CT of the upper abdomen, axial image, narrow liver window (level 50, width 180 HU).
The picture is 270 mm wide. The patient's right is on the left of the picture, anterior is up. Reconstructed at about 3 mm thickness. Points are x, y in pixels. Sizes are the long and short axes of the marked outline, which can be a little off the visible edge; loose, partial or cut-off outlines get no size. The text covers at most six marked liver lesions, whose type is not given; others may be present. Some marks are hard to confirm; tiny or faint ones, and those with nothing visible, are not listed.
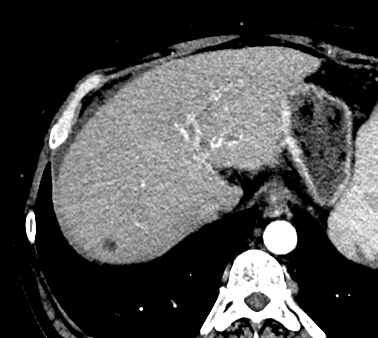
FINDINGS: This slice shows a hypoattenuating lesion in the right liver lobe, toward the back, about 11 x 9 mm. It measures about 20 HU against about 65 HU in the liver around it. Location on the image: (109, 245).
Summary: Hypoattenuating lesion in the right liver lobe, 1.1 cm on this slice.